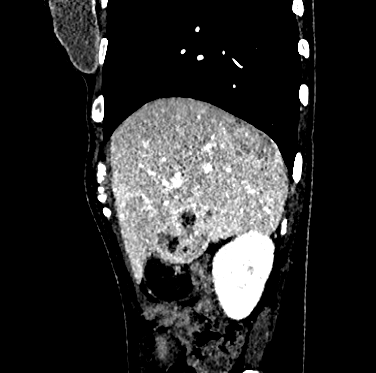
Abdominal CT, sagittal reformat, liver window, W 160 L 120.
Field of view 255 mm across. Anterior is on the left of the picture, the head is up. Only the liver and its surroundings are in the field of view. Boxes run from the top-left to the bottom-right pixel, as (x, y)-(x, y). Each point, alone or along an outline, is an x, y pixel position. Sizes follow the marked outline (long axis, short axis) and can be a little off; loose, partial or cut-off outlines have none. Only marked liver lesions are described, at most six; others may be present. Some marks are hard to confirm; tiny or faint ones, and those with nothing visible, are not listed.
This plane shows a hypoattenuating lesion in the right lobe. It measures about 115 HU against about 150 HU in the liver around it. It is heterogeneous, ranging from about 40 to 160 HU. Its outline is notched, as when neighboring lesions touch. It lies at (190, 244).